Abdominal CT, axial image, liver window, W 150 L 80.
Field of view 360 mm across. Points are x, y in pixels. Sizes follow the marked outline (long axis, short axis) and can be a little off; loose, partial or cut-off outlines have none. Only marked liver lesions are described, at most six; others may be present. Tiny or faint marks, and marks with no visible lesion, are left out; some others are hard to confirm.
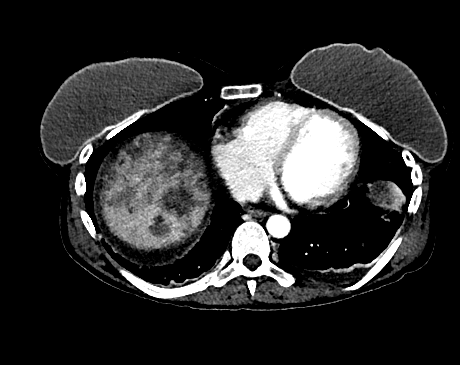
This slice shows at least three marked areas that join into one lesion outside it. (1a) Hypoattenuating part in the right hepatic lobe, at (177, 201). It is larger on the slices below. (1b) Hypoattenuating part, in the liver, subcapsular, at (175, 149). It is larger on the slices below. (1c) Oval hypoattenuating part, in the right hepatic lobe, at (136, 150). This slice passes near its upper end. Part 1a measures about 45 HU against about 85 HU in the liver around it. It is heterogeneous, ranging from about 30 to 85 HU. It could be a cluster of lesions or two adjacent lesions that have merged.